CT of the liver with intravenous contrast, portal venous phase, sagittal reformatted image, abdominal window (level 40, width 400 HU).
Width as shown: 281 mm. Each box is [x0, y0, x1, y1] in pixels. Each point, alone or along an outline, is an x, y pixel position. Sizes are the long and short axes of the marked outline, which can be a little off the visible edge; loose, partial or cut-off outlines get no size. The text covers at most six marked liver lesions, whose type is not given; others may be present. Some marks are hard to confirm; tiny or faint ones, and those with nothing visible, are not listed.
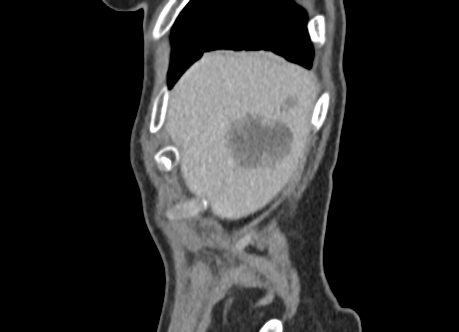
Two marked liver lesions are seen on this plane. (1) Hypoattenuating, poorly enhancing lesion, 40 x 33 mm, in the right hepatic lobe, outline 246,115 257,115 267,121 280,121 285,124 291,132 289,151 274,166 242,167 239,166 233,158 227,141 230,124 232,121. (2) 12 x 8 mm poorly enhancing, hypoattenuating focal lesion in the right hepatic lobe, outline 288,97 295,98 296,104 293,109 280,109 281,103. Lesion 1's attenuation is about 35 HU; the adjacent liver is about 105 HU.